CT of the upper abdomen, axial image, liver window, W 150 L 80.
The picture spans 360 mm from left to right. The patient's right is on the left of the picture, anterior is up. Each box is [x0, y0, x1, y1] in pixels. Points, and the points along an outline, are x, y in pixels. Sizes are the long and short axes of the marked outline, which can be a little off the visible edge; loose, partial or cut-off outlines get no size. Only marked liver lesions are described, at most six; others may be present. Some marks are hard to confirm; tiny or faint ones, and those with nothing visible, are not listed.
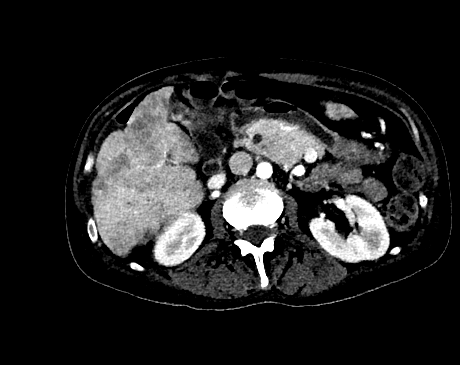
- Findings: There are four marked areas on this slice; they are parts of two liver lesions. (1a) Hypoattenuating part, in the right lobe, toward the front, at (143, 137). It is larger on the slices above. (1b) Oval hypoattenuating part in the right hepatic lobe, at (116, 166). This slice passes near its lower end. (2) Hypoattenuating focal lesion, in the right hepatic lobe, toward the back, at (149, 235). (1c) Hypoattenuating part in the right hepatic lobe, at (101, 185). It is larger on the slices above.
- Appearance: Part 1a's attenuation is about 85 HU; the adjacent liver is about 105 HU.
- Impression: Multiple liver lesions in the right lobe. All are hypoattenuating to the liver.